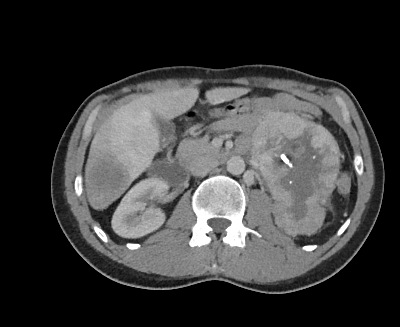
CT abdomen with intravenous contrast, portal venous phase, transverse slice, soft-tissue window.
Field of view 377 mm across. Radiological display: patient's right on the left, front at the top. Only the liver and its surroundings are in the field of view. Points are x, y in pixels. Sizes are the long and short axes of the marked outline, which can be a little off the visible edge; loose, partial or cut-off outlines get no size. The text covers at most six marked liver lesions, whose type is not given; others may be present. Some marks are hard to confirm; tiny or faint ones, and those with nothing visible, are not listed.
FINDINGS: There is a hypoattenuating, poorly enhancing mass lesion in the right hepatic lobe. Its attenuation is about 50 HU; the adjacent liver is about 95 HU. It lies at (105, 175).
Impression: Hypoattenuating, poorly enhancing mass lesion in the right hepatic lobe on this slice.